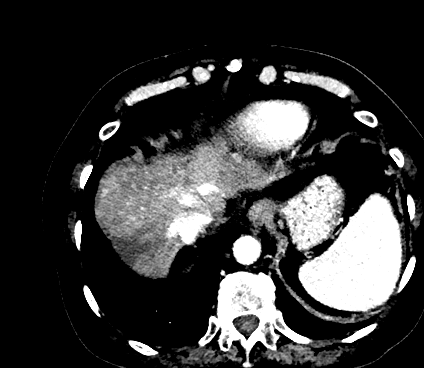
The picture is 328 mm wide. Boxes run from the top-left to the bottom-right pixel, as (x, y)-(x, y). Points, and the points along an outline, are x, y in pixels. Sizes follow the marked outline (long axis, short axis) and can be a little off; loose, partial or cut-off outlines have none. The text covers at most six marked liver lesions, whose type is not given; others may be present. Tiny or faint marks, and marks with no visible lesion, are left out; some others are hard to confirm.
Liver CT, transverse slice, narrow liver window (level 50, width 160 HU).
Description: A hypoattenuating lesion is seen in the liver, subcapsular. It measures about 15 HU against about 45 HU in the liver around it. Location on the image: (129, 250).
IMPRESSION: Hypoattenuating lesion in the liver.